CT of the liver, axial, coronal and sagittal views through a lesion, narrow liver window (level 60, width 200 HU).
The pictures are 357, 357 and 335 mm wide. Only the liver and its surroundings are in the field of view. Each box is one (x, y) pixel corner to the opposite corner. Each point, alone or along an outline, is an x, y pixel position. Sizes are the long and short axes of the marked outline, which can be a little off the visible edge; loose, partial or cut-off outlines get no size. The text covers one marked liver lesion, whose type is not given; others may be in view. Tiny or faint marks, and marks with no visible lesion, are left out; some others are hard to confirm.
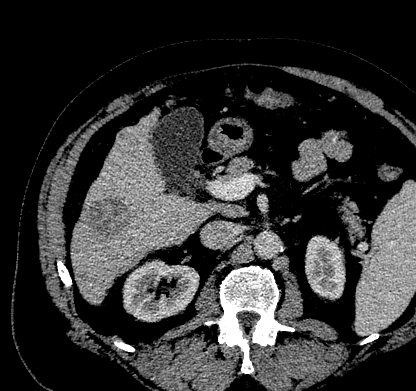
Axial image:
This slice shows a hypoattenuating mass lesion in the right lobe, about 3.8 x 3.1 cm. Its attenuation is about 50 HU; the adjacent liver is about 70 HU. Its edge follows 102,199 116,199 123,203 127,209 128,222 122,229 116,233 107,235 101,234 93,230 85,222 85,214 87,208 92,202.
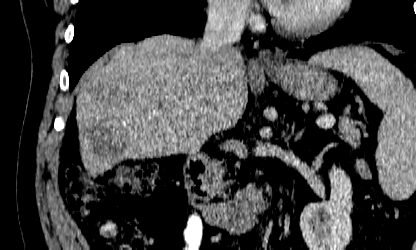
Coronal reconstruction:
4.0 x 3.8 cm. Its outline runs through 108,117 114,117 115,119 122,121 128,135 125,151 120,158 117,158 116,160 103,160 102,158 97,158 97,156 90,151 84,137 85,128 91,124 95,124 96,121 99,121 100,119 107,119.
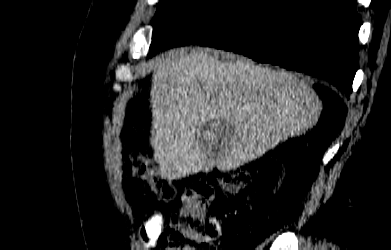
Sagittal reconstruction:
3.9 x 3.1 cm. Its edge follows 218,117 222,117 223,119 226,119 227,121 229,121 234,131 234,141 229,153 225,156 225,158 223,158 222,160 207,160 206,158 204,158 199,148 200,128 202,124 205,123 205,121 209,121 210,119 217,119.
Conclusion: The lesion spans 39 mm transverse, 33 mm anteroposterior and 38 mm craniocaudal, volume about 24 mL.